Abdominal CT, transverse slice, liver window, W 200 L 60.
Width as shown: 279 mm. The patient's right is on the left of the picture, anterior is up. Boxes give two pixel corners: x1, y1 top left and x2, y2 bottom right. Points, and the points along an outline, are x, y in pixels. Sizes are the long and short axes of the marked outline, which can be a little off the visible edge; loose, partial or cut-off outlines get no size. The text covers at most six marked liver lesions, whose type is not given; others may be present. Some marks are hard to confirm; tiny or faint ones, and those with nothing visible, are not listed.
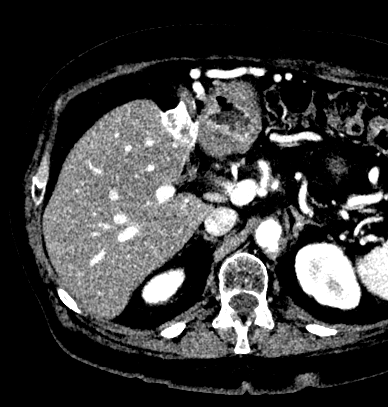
- Findings: There is a hyperattenuating focal lesion in the liver, abutting the liver capsule.
- Appearance: It is hyperattenuating to the liver parenchyma by about 70 HU (140 versus 70 HU). It is heterogeneous.
- Position: (176, 120).
- Impression: Hyperattenuating focal lesion in the liver.